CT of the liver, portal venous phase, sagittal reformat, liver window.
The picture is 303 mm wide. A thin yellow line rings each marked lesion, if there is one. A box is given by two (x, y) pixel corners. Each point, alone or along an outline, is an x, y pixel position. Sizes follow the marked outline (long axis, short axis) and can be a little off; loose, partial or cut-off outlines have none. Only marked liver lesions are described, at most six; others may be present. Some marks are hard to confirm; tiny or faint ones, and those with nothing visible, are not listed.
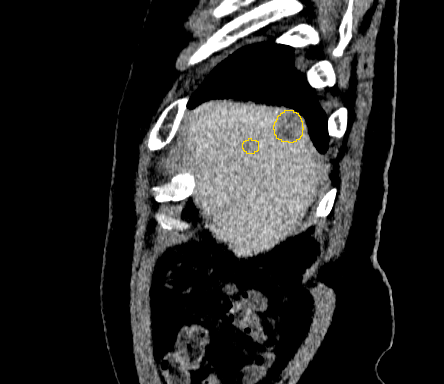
On this image: Two marked liver lesions are seen on this plane. (1) 21 by 19 mm rounded poorly enhancing, hypoattenuating lesion in the right hepatic lobe, toward the back, subcapsular, at (288, 127). (2) 10 by 9 mm slightly hypoattenuating lesion in the right lobe, at (250, 146). Lesion 1 measures about 55 HU against about 85 HU in the liver around it.
IMPRESSION: Two liver lesions in the right lobe, the largest 2.1 cm on this plane.